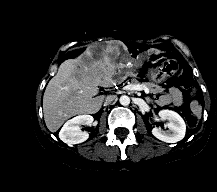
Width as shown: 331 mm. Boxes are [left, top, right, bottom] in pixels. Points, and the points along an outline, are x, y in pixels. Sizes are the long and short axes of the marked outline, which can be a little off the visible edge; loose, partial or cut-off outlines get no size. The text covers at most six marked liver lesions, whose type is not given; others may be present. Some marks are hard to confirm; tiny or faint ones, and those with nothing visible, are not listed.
Portal venous CT of the liver, transverse slice, narrow liver window (level 100, width 180 HU).
Findings: Large hypoattenuating mass mainly in the left lobe. Its attenuation is about 80 HU; the adjacent liver is about 100 HU. It could be a cluster of lesions or two adjacent lesions that have merged. It lies at (114, 52).
Summary: Large hypoattenuating mass mainly in the left lobe on this slice.